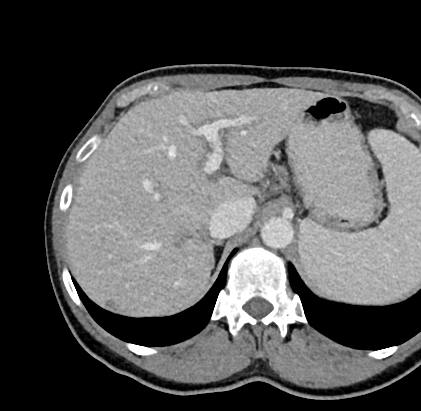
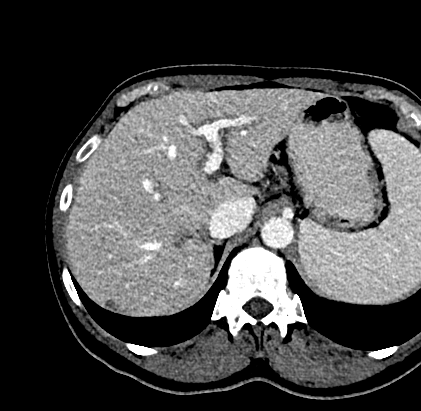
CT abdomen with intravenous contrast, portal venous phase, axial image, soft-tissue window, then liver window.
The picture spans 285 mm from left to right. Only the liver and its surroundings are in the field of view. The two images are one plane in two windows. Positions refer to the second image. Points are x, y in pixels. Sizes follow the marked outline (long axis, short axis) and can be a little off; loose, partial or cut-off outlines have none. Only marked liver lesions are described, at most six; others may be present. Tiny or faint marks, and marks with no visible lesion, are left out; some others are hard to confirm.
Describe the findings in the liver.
A hypoattenuating lesion is seen in the right hepatic lobe, posteriorly, abutting the liver capsule; it measures about 0.8 x 0.6 cm on this slice.
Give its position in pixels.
Position: (111, 305).